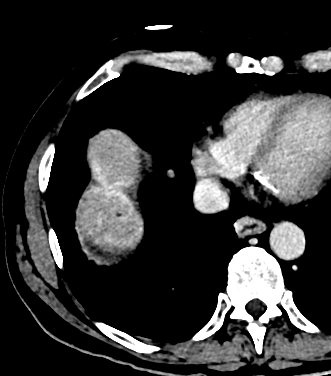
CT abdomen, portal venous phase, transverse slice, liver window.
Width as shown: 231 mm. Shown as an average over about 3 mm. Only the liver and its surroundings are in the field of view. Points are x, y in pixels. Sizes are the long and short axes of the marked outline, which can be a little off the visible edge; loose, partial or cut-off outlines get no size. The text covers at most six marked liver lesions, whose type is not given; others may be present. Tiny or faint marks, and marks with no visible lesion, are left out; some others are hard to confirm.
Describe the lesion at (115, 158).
Round mildly hypoattenuating mass in the right hepatic lobe, subcapsular, about 38 x 33 mm. Its attenuation is about 100 HU; the adjacent liver is about 110 HU.
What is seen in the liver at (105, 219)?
Ovoid slightly hypoattenuating lesion in the right lobe, subcapsular, about 49 x 35 mm. It measures about 95 HU against about 110 HU in the liver around it.